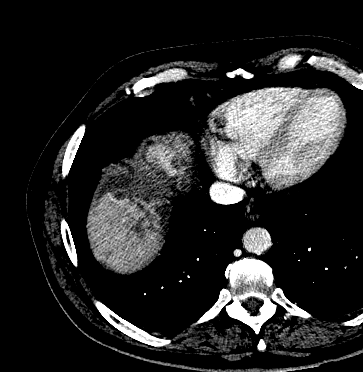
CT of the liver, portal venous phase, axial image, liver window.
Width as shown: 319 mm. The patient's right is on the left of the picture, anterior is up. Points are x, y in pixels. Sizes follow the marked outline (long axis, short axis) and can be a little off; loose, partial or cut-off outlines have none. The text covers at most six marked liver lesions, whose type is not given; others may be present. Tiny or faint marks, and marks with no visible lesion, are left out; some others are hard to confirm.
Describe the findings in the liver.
There are five marked areas on this slice; they are parts of three liver lesions. (1a) Poorly enhancing, hypoattenuating part, in the right liver lobe, at (146, 182). (1b) Slightly hypoattenuating part, in the liver, at (178, 161). (1c) Hypoattenuating part, in the liver, subcapsular, at (186, 182). (2) Hypoattenuating focal lesion, in the right lobe, at (160, 210). (3) 1.4 x 1.0 cm hypoattenuating focal lesion in the right hepatic lobe, at (139, 229).
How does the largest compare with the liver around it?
Part 1a's attenuation is about 45 HU; the adjacent liver is about 85 HU.